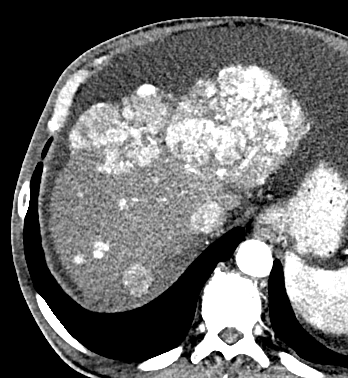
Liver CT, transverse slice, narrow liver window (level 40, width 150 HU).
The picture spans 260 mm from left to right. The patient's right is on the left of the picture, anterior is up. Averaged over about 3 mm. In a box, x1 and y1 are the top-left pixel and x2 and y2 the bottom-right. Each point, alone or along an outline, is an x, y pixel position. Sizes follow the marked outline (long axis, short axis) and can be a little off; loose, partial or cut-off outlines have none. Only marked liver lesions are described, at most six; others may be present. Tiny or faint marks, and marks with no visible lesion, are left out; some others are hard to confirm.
Five focal liver lesions are marked on this slice. (1) Lobulated hyperattenuating lesion in the liver, 177 x 91 mm overall, within x1=70 y1=66 x2=305 y2=186. (2) Hyperattenuating lesion, 23 x 20 mm, in the right liver lobe, toward the back, within x1=126 y1=266 x2=151 y2=295. (3) 17 x 11 mm hyperattenuating lesion in the right lobe, within x1=91 y1=241 x2=109 y2=259. (4) Hyperattenuating lesion, in the right hepatic lobe, at (125, 204). (5) Rounded hyperattenuating lesion, 10 x 9 mm, in the right lobe, toward the back, within x1=73 y1=254 x2=84 y2=265. Lesion 1's attenuation is about 80 HU; the adjacent liver is about 25 HU. Its attenuation is heterogeneous. It could be a cluster of lesions or two adjacent lesions that have merged.